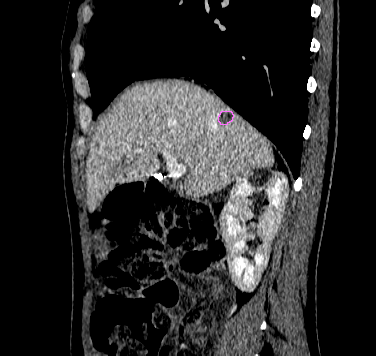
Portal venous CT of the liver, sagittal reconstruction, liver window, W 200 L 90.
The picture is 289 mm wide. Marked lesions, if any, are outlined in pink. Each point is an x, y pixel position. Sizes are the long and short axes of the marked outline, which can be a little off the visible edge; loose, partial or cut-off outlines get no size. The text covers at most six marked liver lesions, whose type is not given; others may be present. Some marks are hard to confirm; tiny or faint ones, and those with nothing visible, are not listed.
A poorly enhancing, hypoattenuating lesion is seen in the liver; it measures about 11 x 9 mm on this plane. It measures about 55 HU against about 110 HU in the liver around it. Its margin is well defined.